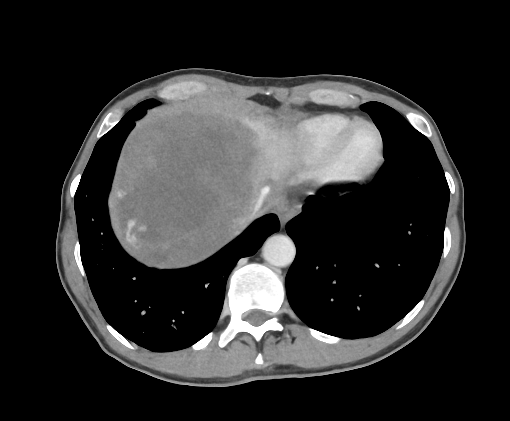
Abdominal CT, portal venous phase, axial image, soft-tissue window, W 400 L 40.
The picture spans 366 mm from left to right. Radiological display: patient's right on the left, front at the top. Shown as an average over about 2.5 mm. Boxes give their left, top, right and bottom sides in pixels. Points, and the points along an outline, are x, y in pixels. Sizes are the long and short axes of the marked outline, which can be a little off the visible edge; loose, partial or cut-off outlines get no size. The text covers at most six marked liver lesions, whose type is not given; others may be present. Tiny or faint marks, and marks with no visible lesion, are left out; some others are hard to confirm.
On this image: There is a large hypoattenuating, poorly enhancing lesion in the liver. It is hypoattenuating to the liver parenchyma by about 35 HU (45 versus 80 HU). Location on the image: (183, 177).
IMPRESSION: Large hypoattenuating, poorly enhancing lesion in the liver.